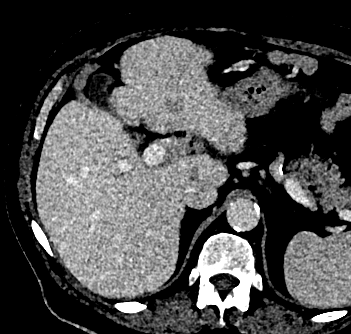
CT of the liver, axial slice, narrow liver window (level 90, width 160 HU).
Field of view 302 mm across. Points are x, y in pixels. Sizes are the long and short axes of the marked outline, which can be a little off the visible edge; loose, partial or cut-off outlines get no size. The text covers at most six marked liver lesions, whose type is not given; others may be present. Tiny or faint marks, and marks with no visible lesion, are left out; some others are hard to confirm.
- Findings: Hypoattenuating lesion in the liver, about 11 x 9 mm.
- Appearance: It is hypoattenuating to the liver parenchyma by about 25 HU (80 versus 105 HU).
- Position: (193, 176).
- Impression: Hypoattenuating lesion in the liver, up to 1.1 cm here.